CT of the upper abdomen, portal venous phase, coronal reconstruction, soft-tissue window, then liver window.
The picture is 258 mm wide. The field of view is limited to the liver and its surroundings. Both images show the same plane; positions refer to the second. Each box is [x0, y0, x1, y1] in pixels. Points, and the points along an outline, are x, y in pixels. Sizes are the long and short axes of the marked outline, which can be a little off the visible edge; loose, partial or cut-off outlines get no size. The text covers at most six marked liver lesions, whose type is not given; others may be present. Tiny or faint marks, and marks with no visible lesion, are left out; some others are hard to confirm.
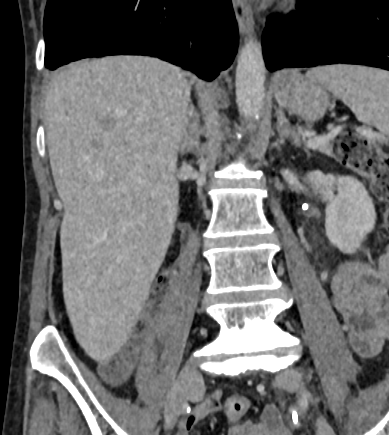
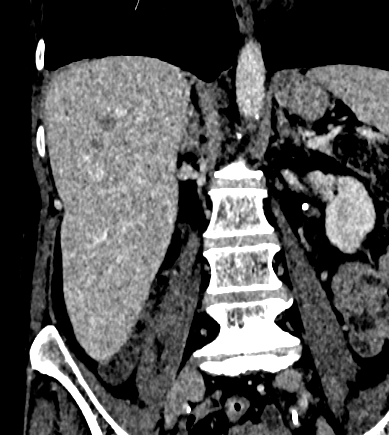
- Findings: Two focal liver lesions are marked on this plane. (1) 1.1 x 1.0 cm hypoattenuating lesion in the right hepatic lobe, outline 105,116 112,117 114,120 114,125 109,130 102,130 98,124 99,120. (2) 0.8 x 0.6 cm hypoattenuating lesion in the right liver lobe, outline 92,140 100,140 102,143 101,147 93,147 91,144.
- Appearance: Lesion 1 measures about 65 HU against about 95 HU in the liver around it.
- Impression: Multiple liver lesions in the right lobe, up to 1.1 cm here.